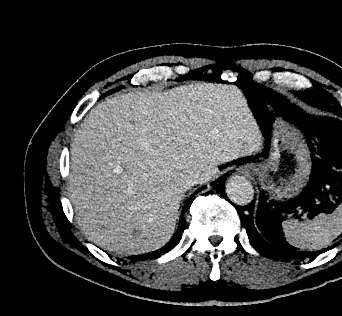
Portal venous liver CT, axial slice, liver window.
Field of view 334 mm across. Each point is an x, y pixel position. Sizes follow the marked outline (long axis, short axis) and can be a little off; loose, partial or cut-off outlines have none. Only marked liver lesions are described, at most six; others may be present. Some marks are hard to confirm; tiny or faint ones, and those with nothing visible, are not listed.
FINDINGS: A hypoattenuating lesion is seen in the right hepatic lobe; it measures about 8 x 6 mm on this slice. At this size it is too small to characterize. It lies at (136, 232).
Summary: Hypoattenuating lesion, 8 mm, in the right hepatic lobe.